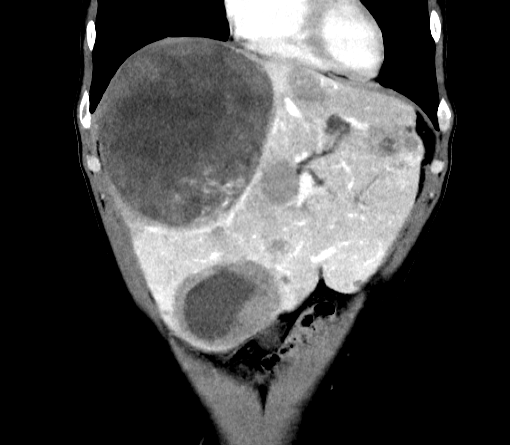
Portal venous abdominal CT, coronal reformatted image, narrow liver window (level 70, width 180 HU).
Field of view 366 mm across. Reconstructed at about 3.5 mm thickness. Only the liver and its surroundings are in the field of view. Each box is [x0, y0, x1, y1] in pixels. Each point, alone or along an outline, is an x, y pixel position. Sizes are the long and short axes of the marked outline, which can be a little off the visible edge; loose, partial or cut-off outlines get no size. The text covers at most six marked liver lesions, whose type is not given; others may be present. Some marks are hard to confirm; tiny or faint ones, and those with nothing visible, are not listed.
FINDINGS: Nine marked liver lesions are seen on this plane. (1) Large poorly enhancing, hypoattenuating lesion, in the liver, subcapsular, at (184, 132). (2) 77 by 51 mm ovoid hypoattenuating lesion in the liver, within [175, 261, 280, 342]. (3) Hypoattenuating lesion in the left liver lobe, at (278, 185). (4) Lobulated hypoattenuating lesion, in the left hepatic lobe, at (378, 147). (5) Hypoattenuating lesion, 35 by 24 mm, in the left lobe, within [288, 61, 325, 103]. (6) Hypoattenuating, poorly enhancing lesion, 16 by 14 mm, in the left liver lobe, within [326, 115, 345, 134]. Lesion 1's attenuation is about 40 HU; the adjacent liver is about 115 HU.
Impression: Multiple liver lesions in both lobes. All are hypoattenuating to the liver.